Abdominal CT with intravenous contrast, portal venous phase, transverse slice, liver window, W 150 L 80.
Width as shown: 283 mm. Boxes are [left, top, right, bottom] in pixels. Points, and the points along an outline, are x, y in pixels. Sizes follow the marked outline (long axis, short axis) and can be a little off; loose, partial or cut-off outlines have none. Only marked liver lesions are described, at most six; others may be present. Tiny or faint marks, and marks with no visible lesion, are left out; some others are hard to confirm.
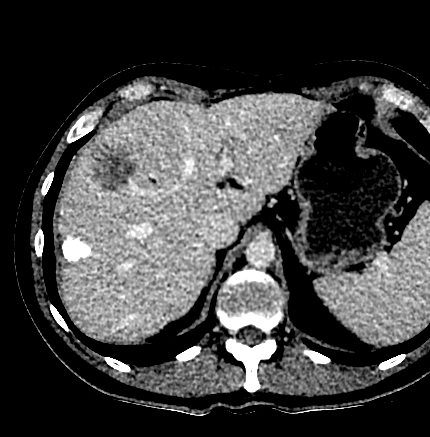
Two focal liver lesions are marked on this slice. (1) 33 by 29 mm round hypoattenuating mass in the right lobe, within [92, 144, 135, 190]. (2) Markedly hyperattenuating focal lesion, 18 by 15 mm, in the right liver lobe, within [63, 239, 89, 260]. Lesion 1 measures about 65 HU against about 100 HU in the liver around it.